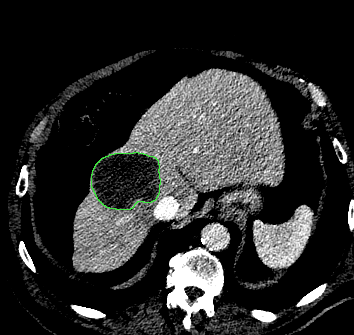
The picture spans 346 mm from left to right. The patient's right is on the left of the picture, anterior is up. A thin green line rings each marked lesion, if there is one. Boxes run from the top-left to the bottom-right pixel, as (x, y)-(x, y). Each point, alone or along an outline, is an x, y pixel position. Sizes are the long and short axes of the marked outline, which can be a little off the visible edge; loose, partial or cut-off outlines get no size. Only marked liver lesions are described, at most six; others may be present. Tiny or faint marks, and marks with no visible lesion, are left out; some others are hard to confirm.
CT abdomen with intravenous contrast, portal venous phase, axial slice, liver window.
- Findings: This slice shows a hypoattenuating mass lesion in the liver, subcapsular, about 6.8 x 5.5 cm.
- Appearance: It measures about 25 HU against about 95 HU in the liver around it.
- Impression: Hypoattenuating mass lesion in the liver, 6.8 cm on this slice.